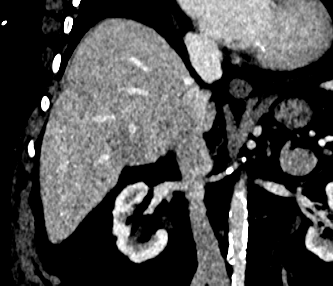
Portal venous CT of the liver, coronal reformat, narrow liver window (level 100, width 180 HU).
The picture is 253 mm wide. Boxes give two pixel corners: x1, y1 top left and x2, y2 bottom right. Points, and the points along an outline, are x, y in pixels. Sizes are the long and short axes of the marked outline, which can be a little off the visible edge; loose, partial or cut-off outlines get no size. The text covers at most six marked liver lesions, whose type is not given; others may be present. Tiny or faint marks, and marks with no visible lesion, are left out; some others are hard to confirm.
Findings: A mildly hypoattenuating lesion is seen in the right hepatic lobe; it measures about 20 by 16 mm on this plane. Its attenuation is about 90 HU; the adjacent liver is about 105 HU. Outline: 123,136 126,136 130,141 137,143 135,157 132,160 121,157 118,152 117,145 120,138.
Impression: Mildly hypoattenuating lesion in the right hepatic lobe, 2.0 cm on this plane.